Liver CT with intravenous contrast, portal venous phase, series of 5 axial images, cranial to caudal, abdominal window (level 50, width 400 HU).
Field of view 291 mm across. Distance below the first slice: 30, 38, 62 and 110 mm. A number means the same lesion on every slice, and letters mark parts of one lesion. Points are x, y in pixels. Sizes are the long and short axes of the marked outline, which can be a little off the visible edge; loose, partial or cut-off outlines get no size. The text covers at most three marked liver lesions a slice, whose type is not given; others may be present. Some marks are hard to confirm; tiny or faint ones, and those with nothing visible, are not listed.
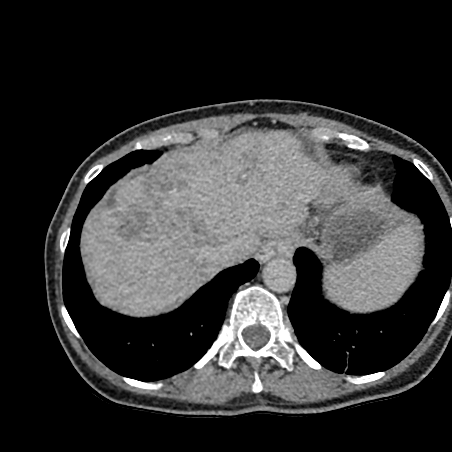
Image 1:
Two focal liver lesions are marked on this slice. (1) Lobulated hypoattenuating mass mostly in the right hepatic lobe, at (151, 213). (2) Hypoattenuating focal lesion in the left hepatic lobe, at (248, 160). Lesion 1's attenuation is about 70 HU; the adjacent liver is about 90 HU. It shows heterogeneous contrast enhancement, from about 40 to 95 HU.
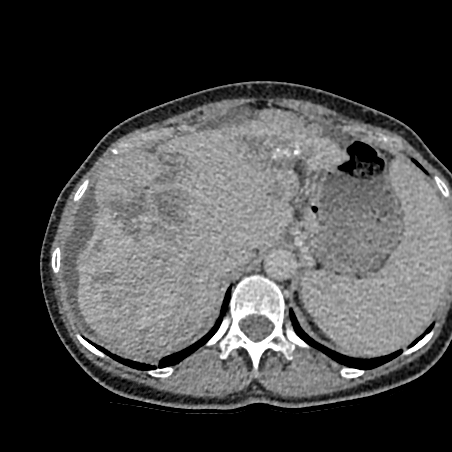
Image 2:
There are four marked areas on this slice; they are parts of two liver lesions. (1a) Large lobulated hypoattenuating part, mainly in the right lobe, at (163, 211). (3a) Lobulated part with heterogeneous enhancement, in the left liver lobe, at (277, 155). (1b) 1.5 x 1.0 cm oval poorly enhancing, hypoattenuating part in the right lobe, at (103, 278). Part 1a's attenuation is about 60 HU; the adjacent liver is about 90 HU. It is partially enhancing, ranging from about 25 to 100 HU.
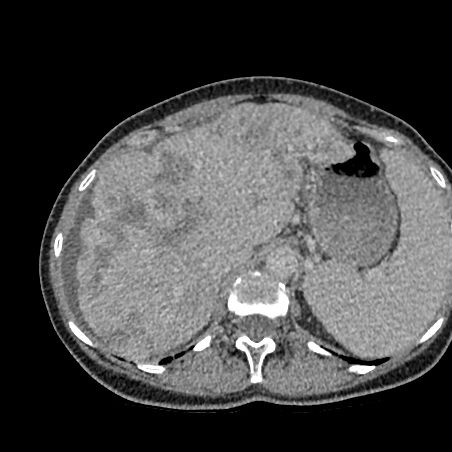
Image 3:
At least two marked liver lesions are seen on this slice. (1) Large hypoattenuating mass lesion mainly in the right lobe, at (129, 211). (3) Hypoattenuating mass, in the left lobe, at (256, 129). Lesion 1's attenuation is about 60 HU; the adjacent liver is about 90 HU. It is partially enhancing, ranging from about 30 to 95 HU.
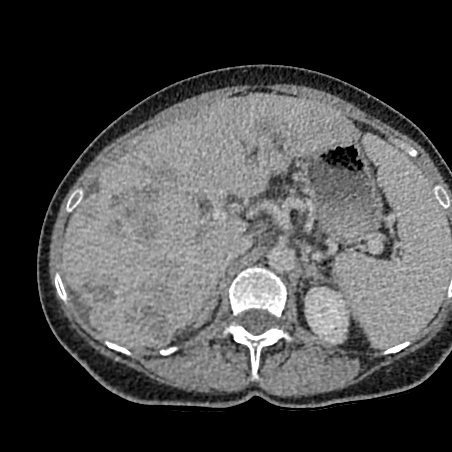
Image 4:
This slice shows four marked areas, which belong to three liver lesions. (1) Hypoattenuating lesion, mainly in the right lobe, at (131, 205). (4a) Hypoattenuating part in the right hepatic lobe, at (152, 310). (3) Hypoattenuating lesion, in the left lobe, at (276, 137). Lesion 1 measures about 70 HU against about 95 HU in the liver around it. It could be a cluster of lesions or two adjacent lesions that have merged.
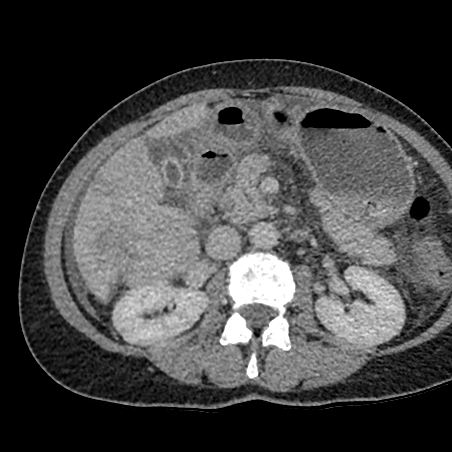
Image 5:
(4) There is a hypoattenuating lesion in the right liver lobe. It is hypoattenuating to the liver parenchyma by about 20 HU (65 versus 85 HU). Position: (119, 244).
Conclusion: Four marked liver lesions are seen on these slices in both lobes.